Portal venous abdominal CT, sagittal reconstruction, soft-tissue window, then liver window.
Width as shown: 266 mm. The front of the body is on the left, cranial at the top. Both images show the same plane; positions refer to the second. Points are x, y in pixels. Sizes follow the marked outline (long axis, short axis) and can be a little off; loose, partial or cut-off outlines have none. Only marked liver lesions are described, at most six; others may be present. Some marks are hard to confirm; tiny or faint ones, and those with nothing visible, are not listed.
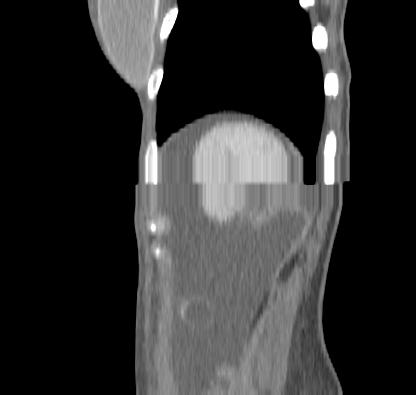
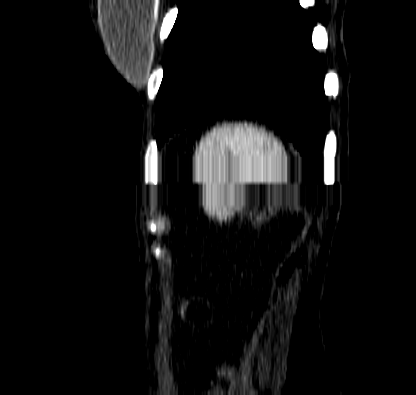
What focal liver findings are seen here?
Hypoattenuating lesion in the right hepatic lobe.
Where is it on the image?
Position: (229, 158).